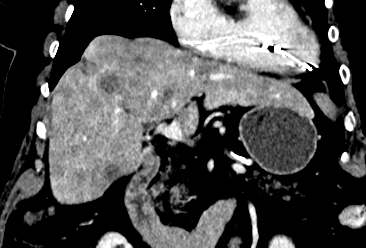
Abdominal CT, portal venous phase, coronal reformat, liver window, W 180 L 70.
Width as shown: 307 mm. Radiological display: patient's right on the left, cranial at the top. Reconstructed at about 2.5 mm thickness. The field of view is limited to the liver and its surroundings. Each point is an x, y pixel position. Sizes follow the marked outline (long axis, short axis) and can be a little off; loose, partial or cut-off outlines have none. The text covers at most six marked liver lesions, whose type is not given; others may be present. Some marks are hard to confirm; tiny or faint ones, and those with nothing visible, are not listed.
Findings: This plane shows at least seven marked areas, which belong to at least six liver lesions. (1) Lobulated hypoattenuating lesion in the right liver lobe, subcapsular, at (103, 173). (2) Slightly hypoattenuating lesion, in the liver, at (165, 100). This plane passes near its edge. (3) 2.4 x 2.2 cm round hypoattenuating, poorly enhancing lesion mainly in the right lobe, at (110, 84). (4a) Hypoattenuating part, in the left lobe, at (203, 70). (5) 1.0 x 0.9 cm rounded hypoattenuating lesion in the right liver lobe, at (65, 91). (4b) Hypoattenuating part in the left lobe, at (186, 60). Lesion 1 measures about 70 HU against about 90 HU in the liver around it. It could be a cluster of lesions or two adjacent lesions that have merged.
Conclusion: Multiple liver lesions in both lobes. All are hypoattenuating to the liver.